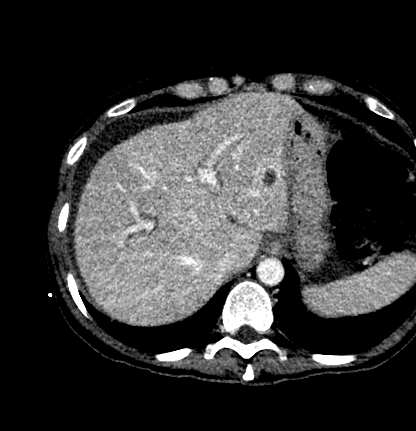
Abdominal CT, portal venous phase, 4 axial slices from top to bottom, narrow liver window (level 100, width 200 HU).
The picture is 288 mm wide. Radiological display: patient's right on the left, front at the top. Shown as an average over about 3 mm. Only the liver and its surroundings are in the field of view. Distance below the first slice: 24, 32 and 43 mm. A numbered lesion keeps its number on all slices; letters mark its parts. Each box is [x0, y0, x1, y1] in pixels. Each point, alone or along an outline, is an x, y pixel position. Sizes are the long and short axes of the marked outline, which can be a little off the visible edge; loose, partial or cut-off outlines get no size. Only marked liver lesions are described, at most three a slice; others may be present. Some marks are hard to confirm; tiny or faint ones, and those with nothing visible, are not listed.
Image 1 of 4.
(1) A hypoattenuating, poorly enhancing lesion is seen in the left liver lobe; it measures about 1.1 x 0.9 cm on this slice. Its attenuation is about 50 HU; the adjacent liver is about 130 HU. It is well circumscribed. It lies within [263, 170, 275, 185].
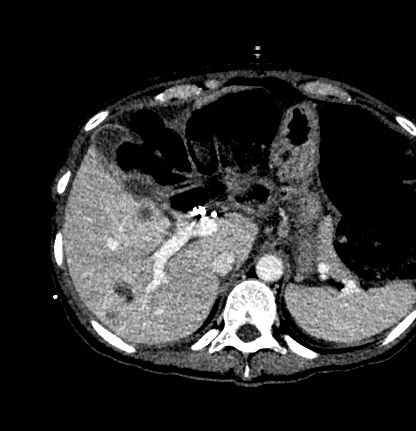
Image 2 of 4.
Three focal liver lesions are marked on this slice. (2) Oval poorly enhancing, hypoattenuating lesion, 1.6 x 1.1 cm, in the right liver lobe, toward the back, within [114, 281, 132, 301]. (3) 1.1 x 1.0 cm hypoattenuating lesion in the right liver lobe, within [138, 205, 152, 219]. (4) Hypoattenuating lesion in the right liver lobe, posteriorly, at (110, 315). This slice passes near its upper end. Lesion 2 is hypoattenuating to the liver parenchyma by about 65 HU (60 versus 125 HU). It is well circumscribed.
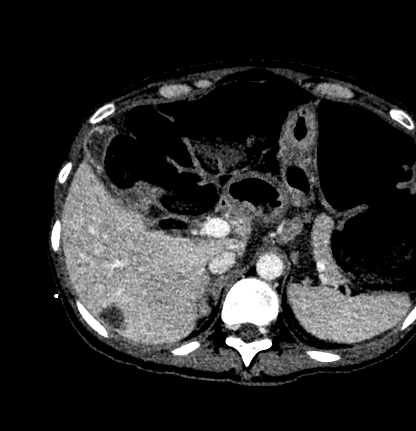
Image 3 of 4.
(4) There is a round hypoattenuating, poorly enhancing lesion in the right lobe, toward the back, measuring about 1.8 x 1.7 cm. It is hypoattenuating to the liver parenchyma by about 80 HU (50 versus 130 HU). Position: [99, 305, 123, 328].
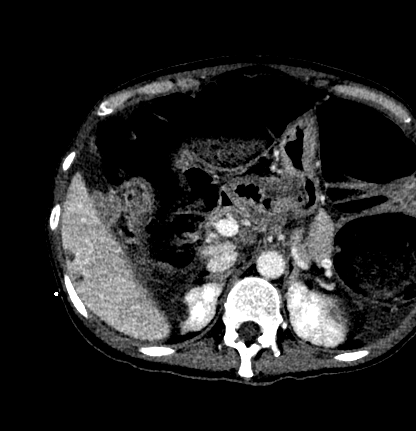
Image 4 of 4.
This slice shows two marked liver lesions. (5) Hypoattenuating lesion, 0.6 cm, in the right lobe, within [67, 252, 74, 260]. (6) Hypoattenuating lesion, 0.4 cm, in the right liver lobe, posteriorly, within [78, 276, 82, 280]. Both are too small to characterize.
Summary: Six marked liver lesions are seen on these slices in both lobes. The largest is 1.7 x 1.7 x 1.7 cm in extent (transverse x anteroposterior x craniocaudal), about 2.5 mL.